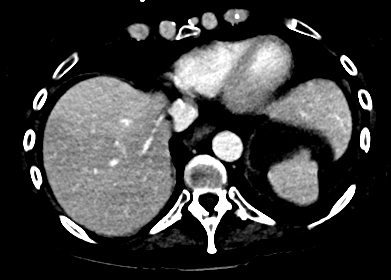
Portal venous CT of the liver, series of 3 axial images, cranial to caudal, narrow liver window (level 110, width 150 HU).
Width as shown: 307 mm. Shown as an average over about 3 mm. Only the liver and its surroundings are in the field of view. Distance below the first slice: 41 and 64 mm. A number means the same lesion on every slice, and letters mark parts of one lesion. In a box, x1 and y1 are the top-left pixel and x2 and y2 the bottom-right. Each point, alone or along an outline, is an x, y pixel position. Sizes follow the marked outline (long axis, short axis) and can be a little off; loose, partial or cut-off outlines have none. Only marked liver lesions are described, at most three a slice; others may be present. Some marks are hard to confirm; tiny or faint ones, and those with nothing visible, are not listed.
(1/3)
No marked lesion here. The liver measures about 120 HU.
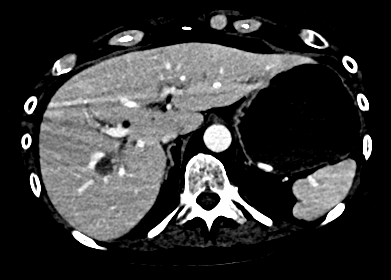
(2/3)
(1) This slice shows a hypoattenuating, poorly enhancing focal lesion in the right lobe, about 16 x 14 mm. Its attenuation is about 60 HU; the adjacent liver is about 120 HU. It is well circumscribed. It lies within x1=95 y1=156 x2=114 y2=174.
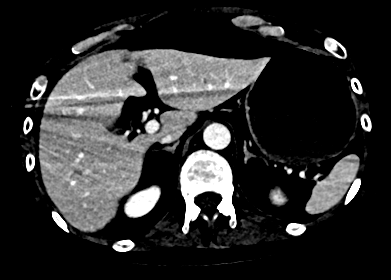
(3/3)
No marked lesion here. Liver attenuation is about 120 HU.
Impression: One liver lesion is marked in the scan in the right lobe. It is 1.6 x 1.5 x 1.4 cm in extent (transverse x anteroposterior x craniocaudal), about 1.6 mL.